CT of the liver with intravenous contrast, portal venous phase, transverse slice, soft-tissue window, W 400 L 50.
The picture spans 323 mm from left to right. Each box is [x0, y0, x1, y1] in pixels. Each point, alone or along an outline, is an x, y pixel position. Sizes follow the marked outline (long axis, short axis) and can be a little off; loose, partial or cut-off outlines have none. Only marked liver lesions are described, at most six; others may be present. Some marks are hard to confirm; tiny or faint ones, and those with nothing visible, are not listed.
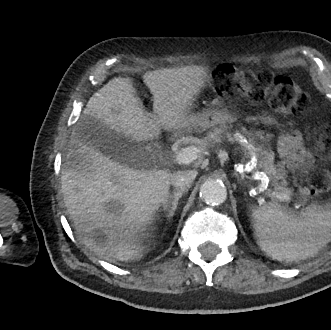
{"findings": "There are five marked areas on this slice; they are parts of four liver lesions. (1) 3.1 x 3.0 cm rounded poorly enhancing, hypoattenuating lesion in the right hepatic lobe, within [64, 142, 92, 171]. (2a) Hypoattenuating part, in the right hepatic lobe, toward the back, at (100, 237). It is larger on the slices above. (2b) Hypoattenuating, poorly enhancing part, in the right liver lobe, at (113, 207). It is larger on the slices above. (3) Hypoattenuating lesion in the right hepatic lobe, at (116, 180). This slice passes near its upper end. (4) Hypoattenuating, poorly enhancing focal lesion, 1.0 x 0.8 cm, in the right liver lobe, anteriorly, within [111, 107, 120, 114].", "appearance": "Lesion 1 measures about 40 HU against about 75 HU in the liver around it.", "impression": "Multiple liver lesions in the right lobe. All are hypoattenuating to the liver."}